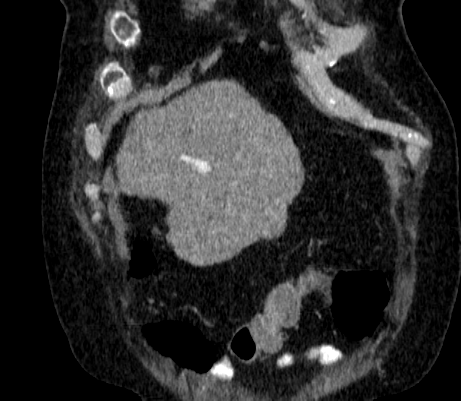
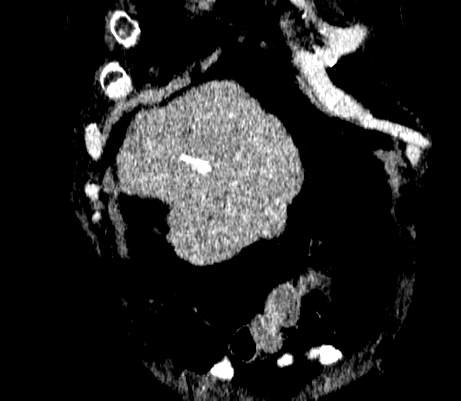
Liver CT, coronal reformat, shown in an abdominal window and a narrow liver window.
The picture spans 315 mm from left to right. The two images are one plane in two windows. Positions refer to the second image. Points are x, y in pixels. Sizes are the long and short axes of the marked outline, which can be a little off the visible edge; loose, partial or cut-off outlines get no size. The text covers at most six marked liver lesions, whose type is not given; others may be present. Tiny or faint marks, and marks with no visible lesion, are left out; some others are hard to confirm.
A hyperattenuating focal lesion is seen in the left lobe. It measures about 175 HU against about 55 HU in the liver around it. Location on the image: (203, 167).